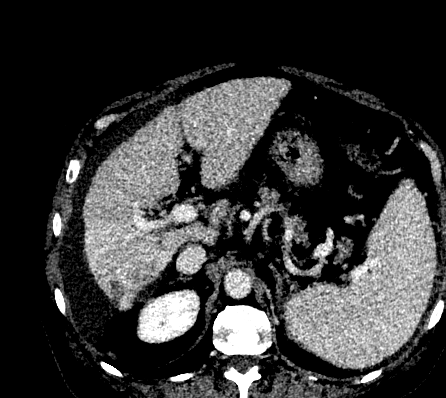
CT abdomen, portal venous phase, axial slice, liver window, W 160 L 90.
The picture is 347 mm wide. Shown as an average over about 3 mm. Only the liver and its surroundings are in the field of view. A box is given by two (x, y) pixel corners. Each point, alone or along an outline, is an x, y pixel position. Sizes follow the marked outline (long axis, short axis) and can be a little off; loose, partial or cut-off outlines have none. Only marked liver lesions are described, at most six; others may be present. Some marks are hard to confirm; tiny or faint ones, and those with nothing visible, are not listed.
{"findings": "A faintly hypoattenuating focal lesion is seen in the right liver lobe, toward the back. This slice passes near its lower end.", "appearance": "It measures about 90 HU against about 105 HU in the liver around it. It enhances unevenly, from about 60 to 125 HU.", "position": "(124, 296).", "impression": "Faintly hypoattenuating focal lesion in the right liver lobe on this slice."}